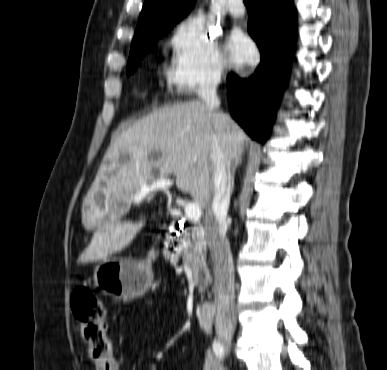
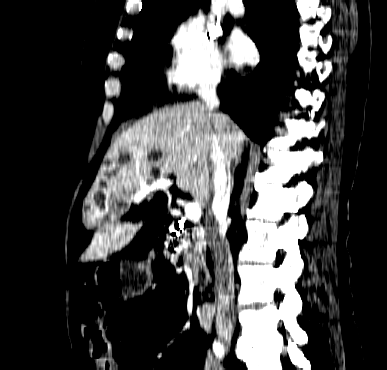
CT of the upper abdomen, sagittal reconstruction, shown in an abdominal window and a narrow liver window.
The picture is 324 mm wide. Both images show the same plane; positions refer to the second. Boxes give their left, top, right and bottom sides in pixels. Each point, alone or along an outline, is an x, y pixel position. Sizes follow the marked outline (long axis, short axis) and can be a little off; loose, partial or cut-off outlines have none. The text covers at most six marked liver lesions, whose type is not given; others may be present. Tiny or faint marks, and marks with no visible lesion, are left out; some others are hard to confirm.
- Findings: There are four marked areas on this plane; they are parts of three liver lesions. (1) Lobulated hypoattenuating mass lesion in the left hepatic lobe, at (97, 208). (2) Hypoattenuating lesion in the left liver lobe, at (110, 166). (3a) 13 by 11 mm hypoattenuating part in the left liver lobe, outline (151, 149) (159, 149) (159, 151) (161, 152) (161, 157) (159, 158) (159, 160) (156, 160) (155, 163) (152, 163) (152, 161) (149, 160) (148, 157). (3b) Hypoattenuating part, 8 mm, in the left lobe, outline (152, 167) (157, 167) (158, 175) (152, 175) (151, 172).
- Appearance: Lesion 1 is hypoattenuating to the liver parenchyma by about 25 HU (85 versus 110 HU). Its attenuation is heterogeneous, from about 40 to 135 HU. Its outline is notched, as when neighboring lesions touch.
- Impression: Multiple liver lesions in the left lobe. All are hypoattenuating to the liver.